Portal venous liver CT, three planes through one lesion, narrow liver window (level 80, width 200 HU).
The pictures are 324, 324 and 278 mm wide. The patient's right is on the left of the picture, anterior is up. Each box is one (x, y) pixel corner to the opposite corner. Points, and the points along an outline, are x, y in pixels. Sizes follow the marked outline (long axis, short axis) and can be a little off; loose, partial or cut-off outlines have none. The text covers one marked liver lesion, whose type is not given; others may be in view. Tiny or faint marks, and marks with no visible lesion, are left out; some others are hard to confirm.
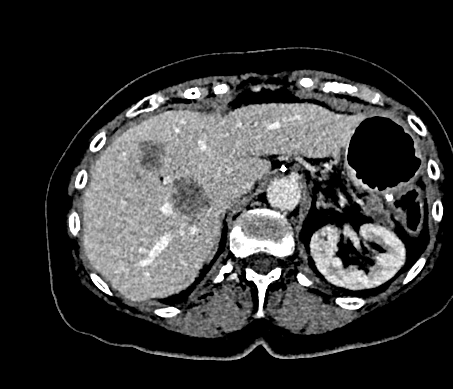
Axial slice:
This slice shows a poorly enhancing, hypoattenuating lesion mainly in the right lobe, about 32 by 26 mm. Its attenuation is about 60 HU; the adjacent liver is about 105 HU. Outline: 181,178 192,178 202,187 210,200 210,205 206,209 194,215 183,214 175,209 171,199 171,190 173,182.
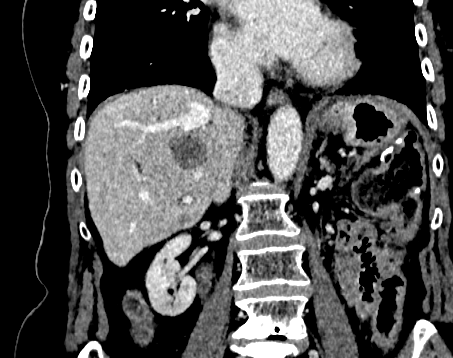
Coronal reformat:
30 by 25 mm. Its edge follows 183,134 190,134 191,136 198,137 206,145 207,148 207,157 204,163 198,165 195,168 192,168 191,170 185,170 184,168 180,167 174,160 170,149 169,144 171,138 182,136.
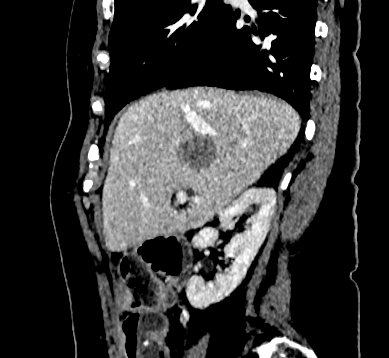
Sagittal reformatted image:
28 by 26 mm. Its outline runs through 194,134 199,134 203,137 209,137 214,144 215,156 213,160 208,167 201,168 200,170 195,170 189,165 183,163 177,154 180,144.
Impression: The lesion has a longest axial diameter of 32 mm over all slices, spans 26 mm from top to bottom and holds about 9.7 mL.